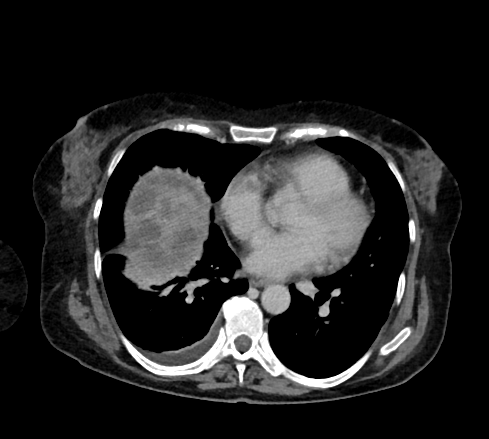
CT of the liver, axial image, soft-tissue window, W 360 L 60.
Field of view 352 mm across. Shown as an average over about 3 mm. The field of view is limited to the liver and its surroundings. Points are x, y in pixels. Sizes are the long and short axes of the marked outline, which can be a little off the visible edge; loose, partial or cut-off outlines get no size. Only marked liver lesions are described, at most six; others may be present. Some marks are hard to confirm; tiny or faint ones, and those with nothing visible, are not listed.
On this image: This slice shows two marked areas that join into one lesion outside it. (1a) Lobulated hypoattenuating part mainly in the right lobe, at (143, 237). This slice passes near its upper end. (1b) Hypoattenuating part, in the liver, at (147, 196). This slice passes near its upper end. Part 1a is hypoattenuating to the liver parenchyma by about 30 HU (35 versus 65 HU). It could be a cluster of lesions or two adjacent lesions that have merged.